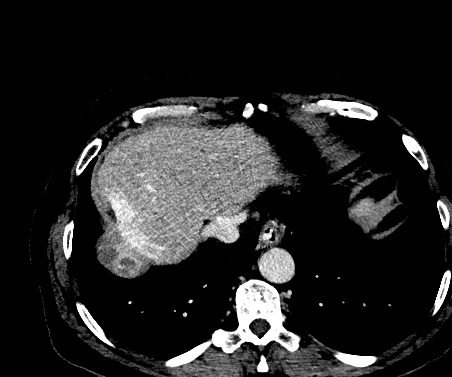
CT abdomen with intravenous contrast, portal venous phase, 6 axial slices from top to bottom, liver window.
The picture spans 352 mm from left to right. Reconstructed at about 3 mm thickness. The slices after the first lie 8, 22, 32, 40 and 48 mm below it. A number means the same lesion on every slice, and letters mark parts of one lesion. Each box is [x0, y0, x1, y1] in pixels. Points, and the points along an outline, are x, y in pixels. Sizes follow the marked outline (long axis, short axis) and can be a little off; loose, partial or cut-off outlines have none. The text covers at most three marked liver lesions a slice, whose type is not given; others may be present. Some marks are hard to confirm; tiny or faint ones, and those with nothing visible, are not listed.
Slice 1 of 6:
(1) A hypoattenuating lesion is seen in the right lobe, toward the back, subcapsular; it measures about 33 x 16 mm on this slice. Its attenuation is about 65 HU; the adjacent liver is about 95 HU. Its bounding box is [98, 247, 137, 274].
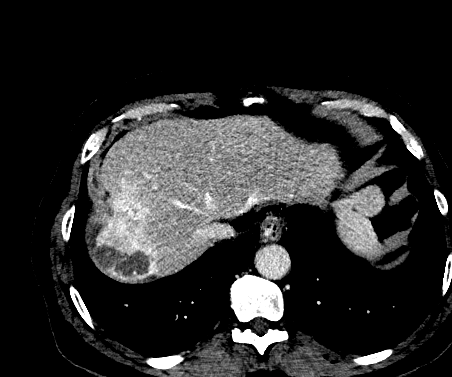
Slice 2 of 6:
(1) This slice shows a poorly enhancing, hypoattenuating lesion in the right liver lobe, posteriorly, about 45 x 20 mm. Its attenuation is about 55 HU; the adjacent liver is about 120 HU. Its bounding box is [93, 245, 149, 276].
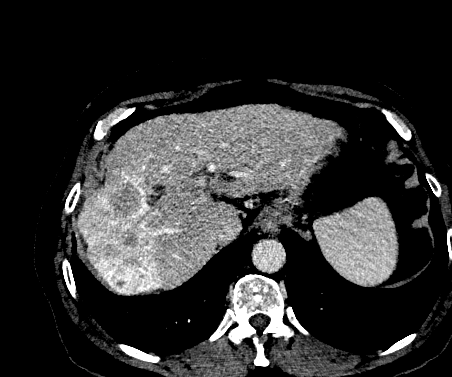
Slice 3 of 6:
This slice shows at least two marked liver lesions. (2) 26 x 23 mm hypoattenuating lesion in the right liver lobe, within [109, 183, 138, 216]. (3) 12 x 11 mm hypoattenuating lesion in the right hepatic lobe, toward the back, within [123, 232, 137, 245]. Lesion 2 is hypoattenuating to the liver parenchyma by about 25 HU (95 versus 120 HU).
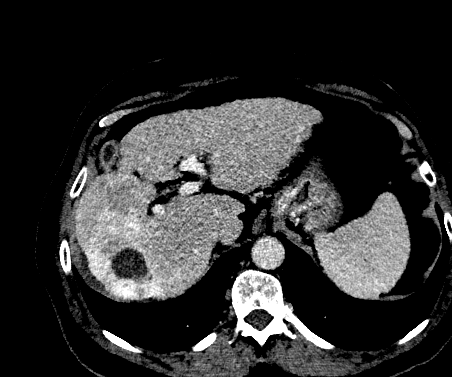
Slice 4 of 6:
Two marked liver lesions are seen on this slice. (1) Hypoattenuating mass, 30 x 24 mm, in the right lobe, posteriorly, within [112, 249, 147, 280]. (2) 27 x 24 mm faintly hypoattenuating lesion in the right hepatic lobe, within [106, 181, 135, 213]. Lesion 1 measures about 25 HU against about 120 HU in the liver around it. Its margin is well defined.
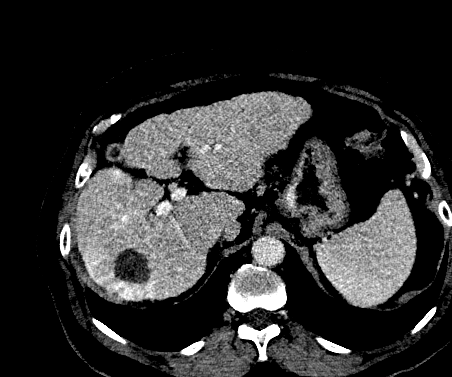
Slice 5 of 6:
(1) This slice shows a round hypoattenuating lesion in the right lobe, posteriorly, about 30 x 26 mm. It is hypoattenuating to the liver parenchyma by about 85 HU (25 versus 110 HU). Its margin is well defined. Location on the image: [114, 249, 149, 283].
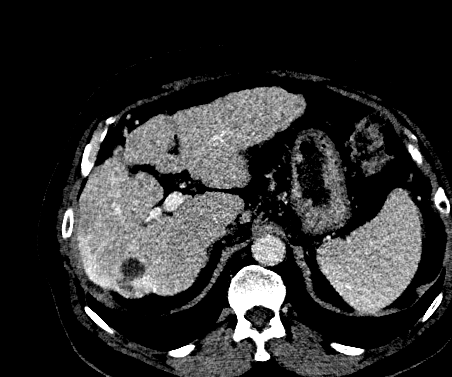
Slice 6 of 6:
(1) There is a lobulated hypoattenuating focal lesion in the right liver lobe, toward the back, measuring about 25 x 18 mm overall. It is hypoattenuating to the liver parenchyma by about 85 HU (30 versus 115 HU). It could be a cluster of lesions or two adjacent lesions that have merged. Its bounding box is [121, 258, 145, 288].
Summary: The scan holds three marked liver lesions in the right lobe. The largest is 4.6 x 3.5 x 5.5 cm in extent (transverse x anteroposterior x craniocaudal), about 24 mL. Total marked lesion volume is about 34 mL.